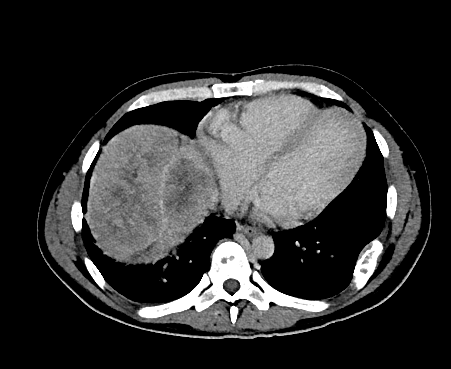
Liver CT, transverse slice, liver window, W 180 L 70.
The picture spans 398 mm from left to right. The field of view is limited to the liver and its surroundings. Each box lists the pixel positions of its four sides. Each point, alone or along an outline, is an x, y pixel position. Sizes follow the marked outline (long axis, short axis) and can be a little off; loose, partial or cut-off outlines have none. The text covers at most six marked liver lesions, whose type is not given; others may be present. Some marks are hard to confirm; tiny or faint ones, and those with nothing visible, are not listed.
Large nearly isoattenuating lesion mainly in the right lobe, abutting the liver capsule. It measures about 65 HU against about 70 HU in the liver around it. It lies at (141, 178).